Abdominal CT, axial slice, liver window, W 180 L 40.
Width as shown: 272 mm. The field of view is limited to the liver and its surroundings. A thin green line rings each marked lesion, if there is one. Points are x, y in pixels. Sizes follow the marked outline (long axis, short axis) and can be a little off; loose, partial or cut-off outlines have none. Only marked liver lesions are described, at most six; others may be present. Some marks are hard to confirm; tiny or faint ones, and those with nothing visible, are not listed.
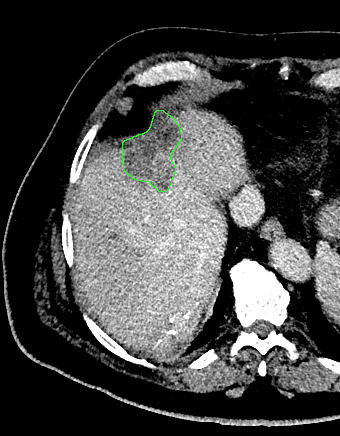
Findings: A lobulated hypoattenuating lesion is seen in the liver, subcapsular; it measures about 6.4 x 4.6 cm overall on this slice. It is hypoattenuating to the liver parenchyma by about 30 HU (30 versus 60 HU). Its outline is notched, as when neighboring lesions touch.
Conclusion: Lobulated hypoattenuating lesion in the liver, 6.4 cm on this slice.